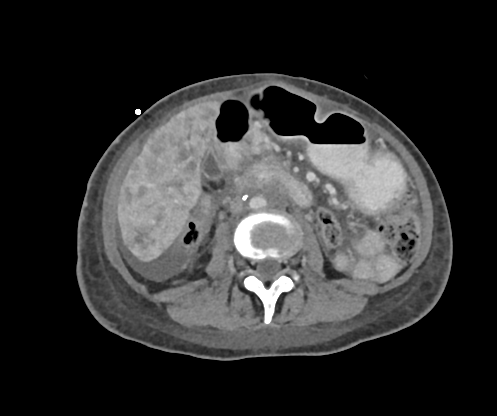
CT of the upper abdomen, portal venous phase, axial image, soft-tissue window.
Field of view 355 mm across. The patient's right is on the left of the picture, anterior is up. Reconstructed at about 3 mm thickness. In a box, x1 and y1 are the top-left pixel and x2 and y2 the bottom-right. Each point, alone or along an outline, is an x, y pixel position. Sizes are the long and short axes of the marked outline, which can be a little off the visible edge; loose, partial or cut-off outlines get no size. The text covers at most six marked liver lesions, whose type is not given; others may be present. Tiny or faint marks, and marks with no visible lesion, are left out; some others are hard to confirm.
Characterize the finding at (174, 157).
Large lobulated mass lesion with heterogeneous enhancement mostly in the right hepatic lobe. Its values run from about 55 to 110 HU. Its outline is notched, as when neighboring lesions touch.
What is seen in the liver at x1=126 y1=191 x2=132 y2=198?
Hypoattenuating lesion in the right hepatic lobe, about 6 mm. It is too small to characterize.
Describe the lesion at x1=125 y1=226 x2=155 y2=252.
Round hypoattenuating focal lesion in the right lobe, about 23 x 20 mm. It is hypoattenuating to the liver parenchyma by about 30 HU (75 versus 105 HU). It enhances unevenly, from about 40 to 100 HU.